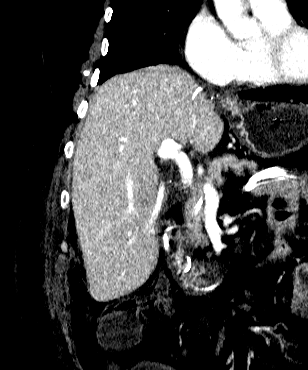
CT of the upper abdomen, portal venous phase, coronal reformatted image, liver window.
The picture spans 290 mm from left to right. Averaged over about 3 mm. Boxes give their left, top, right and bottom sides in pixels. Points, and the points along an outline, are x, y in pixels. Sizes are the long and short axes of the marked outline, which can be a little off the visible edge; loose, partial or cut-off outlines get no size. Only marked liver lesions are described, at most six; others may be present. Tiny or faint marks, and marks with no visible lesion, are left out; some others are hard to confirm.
Findings: No marked lesion here. Liver attenuation is about 105 HU.